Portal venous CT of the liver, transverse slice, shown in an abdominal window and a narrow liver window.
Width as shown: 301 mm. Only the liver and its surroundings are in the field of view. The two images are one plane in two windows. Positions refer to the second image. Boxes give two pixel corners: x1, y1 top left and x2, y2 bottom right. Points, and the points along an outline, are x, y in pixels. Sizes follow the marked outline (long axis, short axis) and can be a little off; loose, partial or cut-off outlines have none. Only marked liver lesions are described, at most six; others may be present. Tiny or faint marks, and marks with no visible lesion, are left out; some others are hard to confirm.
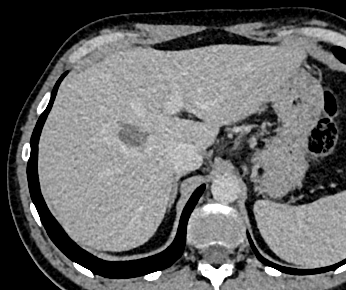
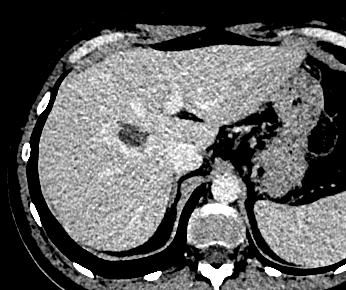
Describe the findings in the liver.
Ovoid hypoattenuating focal lesion mostly in the right hepatic lobe, about 25 x 18 mm.
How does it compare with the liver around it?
It is hypoattenuating to the liver parenchyma by about 65 HU (40 versus 105 HU). Its margin is well defined.
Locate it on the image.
Its edge follows 122,124 129,124 136,126 142,132 145,133 146,137 144,142 139,145 130,145 125,143 119,136 119,132.